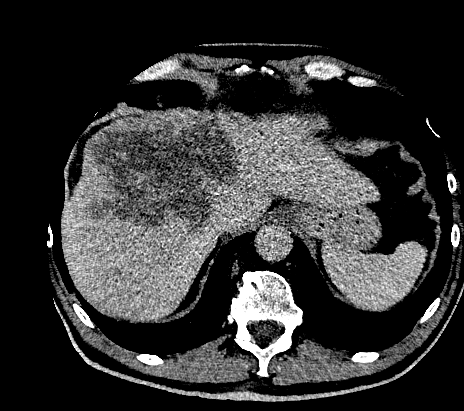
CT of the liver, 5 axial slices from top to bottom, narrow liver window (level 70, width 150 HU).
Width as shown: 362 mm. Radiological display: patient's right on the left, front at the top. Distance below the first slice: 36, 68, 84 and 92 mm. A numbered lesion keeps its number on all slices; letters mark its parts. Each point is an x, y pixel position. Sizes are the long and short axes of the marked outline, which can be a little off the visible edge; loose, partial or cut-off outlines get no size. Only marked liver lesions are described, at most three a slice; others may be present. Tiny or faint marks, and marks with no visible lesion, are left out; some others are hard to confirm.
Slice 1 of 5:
This slice shows two marked areas that join into one lesion outside it. (1a) Large hypoattenuating part mainly in the right lobe, at (143, 169). (1b) Hypoattenuating part, in the left liver lobe, at (236, 120). Part 1a is hypoattenuating to the liver parenchyma by about 35 HU (45 versus 80 HU).
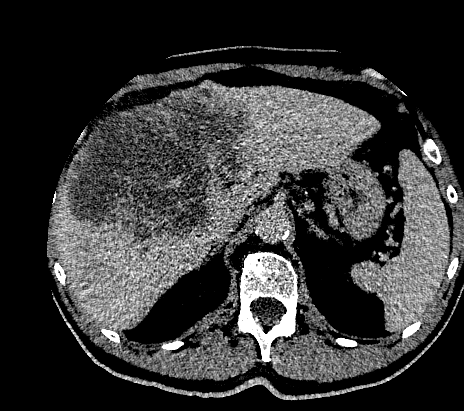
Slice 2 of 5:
(1) This slice shows a hypoattenuating lesion in the liver, about 15.8 x 10.8 cm. Its attenuation is about 40 HU; the adjacent liver is about 75 HU.
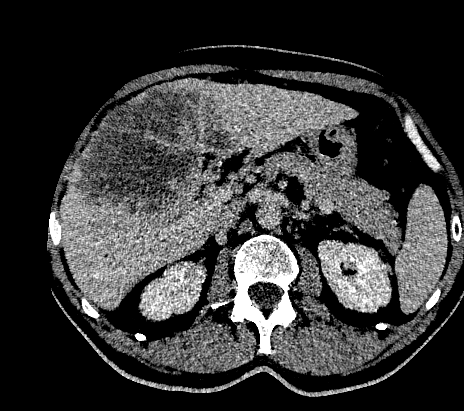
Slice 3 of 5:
(1) A hypoattenuating lesion is seen mostly in the right hepatic lobe; it measures about 12.7 x 8.7 cm on this slice. It is hypoattenuating to the liver parenchyma by about 35 HU (40 versus 75 HU).
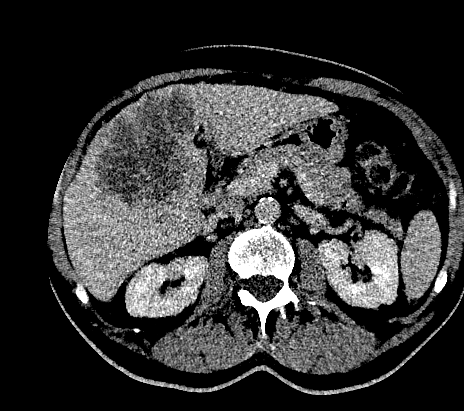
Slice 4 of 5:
(1) Hypoattenuating mass mainly in the right lobe, about 9.9 x 7.7 cm. Its attenuation is about 40 HU; the adjacent liver is about 75 HU.
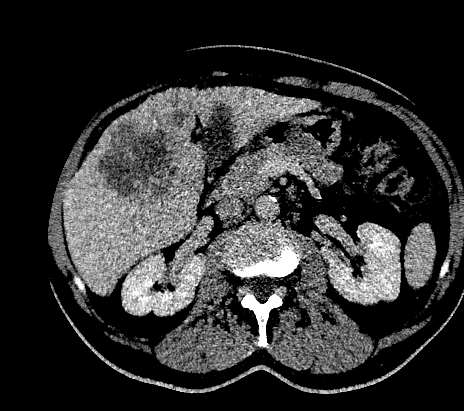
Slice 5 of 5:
One marked liver lesion appears as two separate parts on this slice. (1a) Large hypoattenuating part, mainly in the right lobe, at (137, 161). It is larger on the slices above. (1b) Hypoattenuating part, in the liver, at (180, 118). It is larger on the slices above. Part 1a measures about 45 HU against about 80 HU in the liver around it.
Conclusion: Marked liver lesions in the right lobe; areas that are separate on one slice join above or below it.